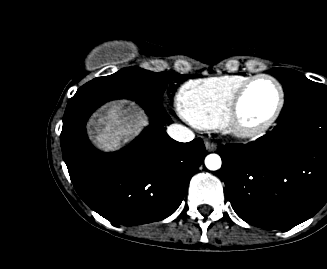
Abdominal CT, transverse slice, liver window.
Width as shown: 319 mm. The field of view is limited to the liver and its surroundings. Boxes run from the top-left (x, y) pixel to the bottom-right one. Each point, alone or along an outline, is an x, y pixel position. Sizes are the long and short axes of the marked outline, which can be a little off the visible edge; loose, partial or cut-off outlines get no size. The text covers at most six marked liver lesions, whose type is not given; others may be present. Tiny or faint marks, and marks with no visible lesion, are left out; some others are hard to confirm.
Findings: One marked liver lesion appears as two separate parts on this slice. (1a) Hypoattenuating part, in the right hepatic lobe, at (99, 125). It is larger on the slices below. (1b) Hypoattenuating part, in the right liver lobe, at (127, 109). This slice passes near its upper end. Part 1a's attenuation is about 75 HU; the adjacent liver is about 95 HU.